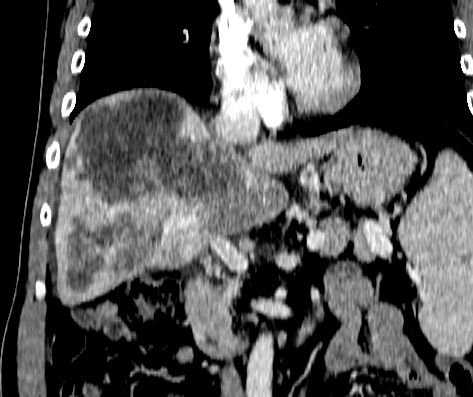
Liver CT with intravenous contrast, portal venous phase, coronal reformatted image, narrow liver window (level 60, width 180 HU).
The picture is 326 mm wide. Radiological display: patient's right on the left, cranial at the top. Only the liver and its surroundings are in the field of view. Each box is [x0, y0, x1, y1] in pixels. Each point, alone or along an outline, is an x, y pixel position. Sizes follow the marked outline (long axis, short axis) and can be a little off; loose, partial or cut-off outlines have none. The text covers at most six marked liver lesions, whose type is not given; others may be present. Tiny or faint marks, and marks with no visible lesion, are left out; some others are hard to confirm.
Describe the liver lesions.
This plane shows two marked areas that join into one lesion outside it. (1a) Large lobulated hypoattenuating part mostly in the right hepatic lobe, at (131, 149). (1b) Poorly enhancing, hypoattenuating part, 66 by 39 mm overall, in the right lobe, outline 119,215 127,215 152,238 148,257 131,272 114,272 112,249 105,248 101,252 103,266 94,273 90,286 83,292 75,292 67,283 67,238 72,220 80,218 90,229 97,229 112,223.
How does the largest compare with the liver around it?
Part 1a measures about 30 HU against about 85 HU in the liver around it. It enhances only in part, measuring from about 5 to 65 HU. It may consist of adjoining lesions.